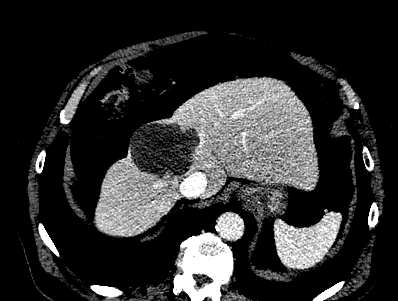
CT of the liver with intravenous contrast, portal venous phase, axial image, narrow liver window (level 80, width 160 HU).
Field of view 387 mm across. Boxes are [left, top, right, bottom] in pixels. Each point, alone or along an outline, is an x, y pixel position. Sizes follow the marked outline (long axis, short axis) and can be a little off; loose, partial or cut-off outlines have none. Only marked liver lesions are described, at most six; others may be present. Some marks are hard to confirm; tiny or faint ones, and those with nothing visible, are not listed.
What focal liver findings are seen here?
This slice shows a hypoattenuating lesion in the liver, abutting the liver capsule, about 6.8 x 5.3 cm.
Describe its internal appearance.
Its attenuation is about 25 HU; the adjacent liver is about 105 HU. It is well circumscribed.
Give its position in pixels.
Location on the image: [130, 123, 198, 176].